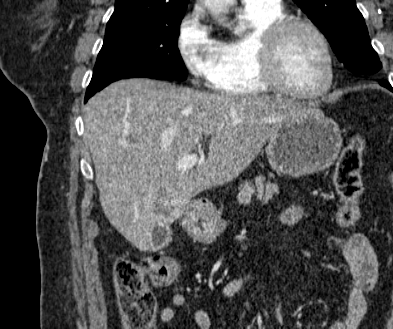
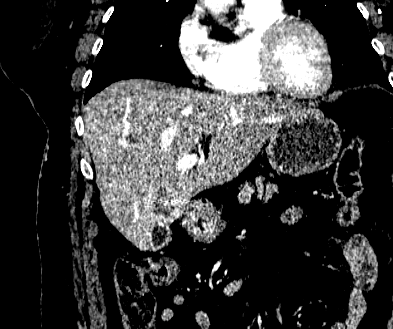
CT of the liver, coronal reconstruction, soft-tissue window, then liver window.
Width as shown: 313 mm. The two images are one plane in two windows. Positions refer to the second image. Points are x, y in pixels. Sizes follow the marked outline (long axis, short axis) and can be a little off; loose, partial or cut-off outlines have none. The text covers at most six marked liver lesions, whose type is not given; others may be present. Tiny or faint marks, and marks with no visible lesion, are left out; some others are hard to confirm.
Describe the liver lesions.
Two focal liver lesions are marked on this plane. (1) Hypoattenuating lesion, in the liver, at (161, 208). (2) Hypoattenuating lesion, 9 mm, in the liver, at (132, 138).
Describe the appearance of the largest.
Lesion 1 is hypoattenuating to the liver parenchyma by about 35 HU (50 versus 85 HU).